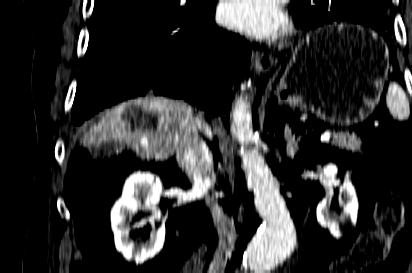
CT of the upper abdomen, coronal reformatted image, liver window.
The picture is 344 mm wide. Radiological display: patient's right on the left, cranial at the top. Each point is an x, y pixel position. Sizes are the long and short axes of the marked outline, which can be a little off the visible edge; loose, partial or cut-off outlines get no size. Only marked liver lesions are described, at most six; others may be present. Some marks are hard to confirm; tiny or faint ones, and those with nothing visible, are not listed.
Findings: Hypoattenuating mass in the liver, about 32 x 24 mm. It measures about 60 HU against about 130 HU in the liver around it.
IMPRESSION: Hypoattenuating mass in the liver, up to 3.2 cm here.